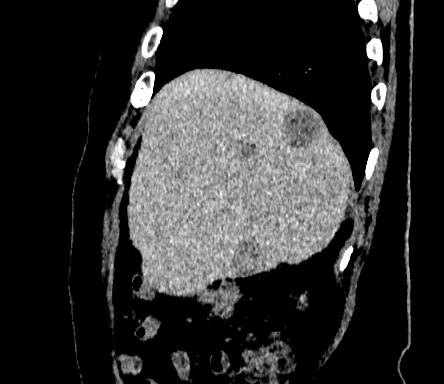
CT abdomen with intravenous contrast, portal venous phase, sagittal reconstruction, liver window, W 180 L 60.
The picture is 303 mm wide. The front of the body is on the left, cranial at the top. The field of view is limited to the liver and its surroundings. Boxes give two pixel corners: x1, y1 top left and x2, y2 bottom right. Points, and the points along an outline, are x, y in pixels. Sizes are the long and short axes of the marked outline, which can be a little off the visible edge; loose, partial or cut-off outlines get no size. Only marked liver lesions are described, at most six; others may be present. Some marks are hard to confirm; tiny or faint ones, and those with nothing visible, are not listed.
FINDINGS: Four marked liver lesions are seen on this plane. (1) Hypoattenuating, poorly enhancing lesion, 2.8 x 2.6 cm, in the right liver lobe, posteriorly, subcapsular, within x1=283 y1=109 x2=321 y2=147. (2) Mildly hypoattenuating lesion, 2.3 x 2.2 cm, in the right lobe, within x1=232 y1=241 x2=263 y2=273. (3) Rounded poorly enhancing, hypoattenuating lesion, 1.3 x 1.2 cm, in the right hepatic lobe, within x1=238 y1=139 x2=256 y2=157. (4) Hypoattenuating lesion, in the right hepatic lobe, at (229, 77). Lesion 1's attenuation is about 50 HU; the adjacent liver is about 85 HU.
Impression: Four liver lesions in the right lobe, the largest 2.8 cm on this plane. All are hypoattenuating to the liver.